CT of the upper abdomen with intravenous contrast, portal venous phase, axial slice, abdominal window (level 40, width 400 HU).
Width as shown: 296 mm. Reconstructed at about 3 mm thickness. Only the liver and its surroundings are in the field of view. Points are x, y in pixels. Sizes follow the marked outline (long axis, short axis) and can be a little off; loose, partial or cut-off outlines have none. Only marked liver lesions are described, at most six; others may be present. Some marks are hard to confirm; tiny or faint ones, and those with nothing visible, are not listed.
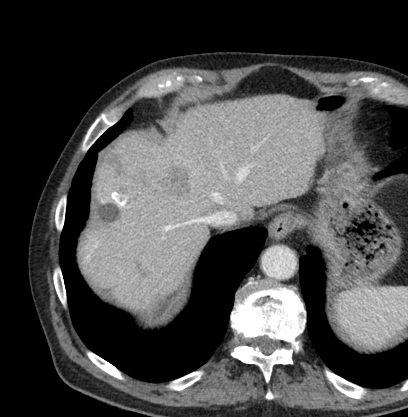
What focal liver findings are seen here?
This slice shows at least two marked liver lesions. (1) 2.4 x 2.2 cm hypoattenuating focal lesion in the liver, at (176, 182). (2) 2.0 x 1.6 cm hypoattenuating lesion in the right hepatic lobe, at (107, 213).
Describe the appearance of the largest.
Lesion 1 measures about 75 HU against about 105 HU in the liver around it.